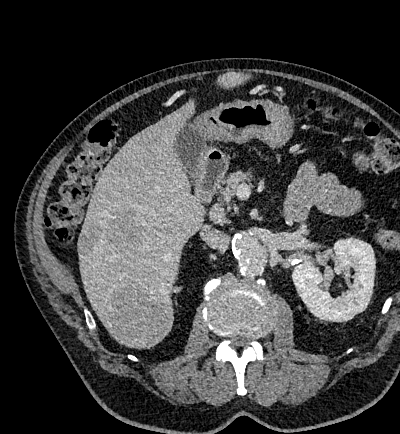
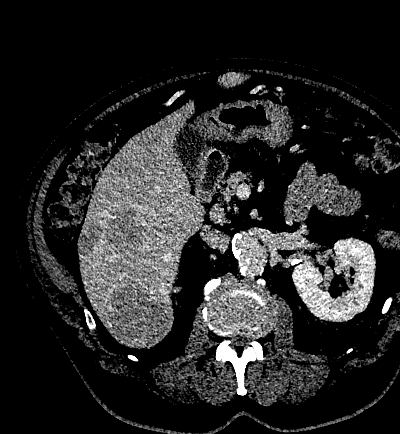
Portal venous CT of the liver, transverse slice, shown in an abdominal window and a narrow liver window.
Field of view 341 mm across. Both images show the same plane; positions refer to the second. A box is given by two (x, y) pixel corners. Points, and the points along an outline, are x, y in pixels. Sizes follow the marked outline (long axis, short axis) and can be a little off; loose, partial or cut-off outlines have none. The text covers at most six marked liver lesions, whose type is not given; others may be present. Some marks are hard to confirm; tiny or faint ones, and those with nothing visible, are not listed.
Findings: One marked liver lesion appears as two separate parts on this slice. (1a) Hypoattenuating part, in the right hepatic lobe, posteriorly, at (131, 310). This slice passes near its lower end. (1b) Lobulated hypoattenuating part, in the right lobe, at (123, 231). This slice passes near its lower end. Part 1a is hypoattenuating to the liver parenchyma by about 20 HU (75 versus 95 HU).